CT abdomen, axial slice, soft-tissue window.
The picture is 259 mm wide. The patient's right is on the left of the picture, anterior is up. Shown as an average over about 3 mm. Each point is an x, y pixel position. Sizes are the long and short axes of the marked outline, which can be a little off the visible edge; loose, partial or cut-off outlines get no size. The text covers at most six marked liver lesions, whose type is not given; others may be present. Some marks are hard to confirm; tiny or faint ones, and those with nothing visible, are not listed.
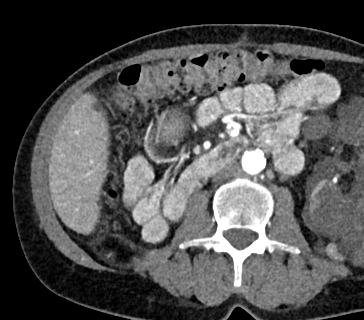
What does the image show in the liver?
There is a hypoattenuating lesion in the right liver lobe, anteriorly, subcapsular, measuring about 8 by 6 mm. It is too small to characterize.
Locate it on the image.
Location on the image: (97, 105).